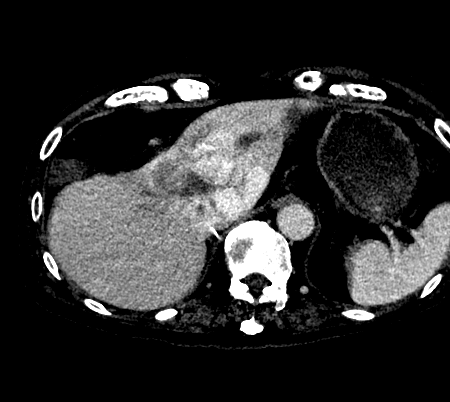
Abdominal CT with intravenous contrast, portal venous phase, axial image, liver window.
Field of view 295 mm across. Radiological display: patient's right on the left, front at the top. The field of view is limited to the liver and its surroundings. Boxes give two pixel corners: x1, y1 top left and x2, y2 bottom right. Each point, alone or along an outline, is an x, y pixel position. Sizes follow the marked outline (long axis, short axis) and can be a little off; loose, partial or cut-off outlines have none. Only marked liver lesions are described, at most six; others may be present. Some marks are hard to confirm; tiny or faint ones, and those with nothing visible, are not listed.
FINDINGS: A large mass with heterogeneous enhancement is seen in the liver. Its values run from about 75 to 200 HU. Position: (220, 181).
Summary: Large mass with heterogeneous enhancement in the liver.